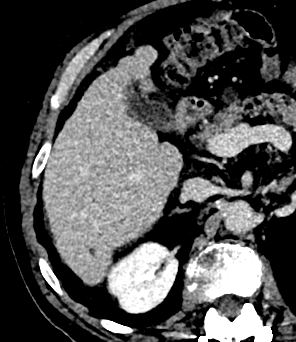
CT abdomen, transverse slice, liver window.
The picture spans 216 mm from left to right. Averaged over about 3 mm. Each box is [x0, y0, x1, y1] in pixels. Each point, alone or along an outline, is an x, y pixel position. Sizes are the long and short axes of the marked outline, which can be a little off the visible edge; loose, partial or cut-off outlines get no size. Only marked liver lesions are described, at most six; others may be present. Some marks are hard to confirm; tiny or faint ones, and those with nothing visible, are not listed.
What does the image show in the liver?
This slice shows a hypoattenuating lesion in the right liver lobe, toward the back, about 6 mm. At this size it is too small to characterize.
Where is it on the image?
Location on the image: [88, 247, 95, 254].